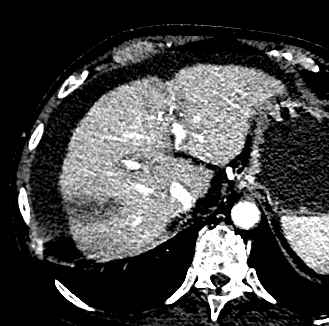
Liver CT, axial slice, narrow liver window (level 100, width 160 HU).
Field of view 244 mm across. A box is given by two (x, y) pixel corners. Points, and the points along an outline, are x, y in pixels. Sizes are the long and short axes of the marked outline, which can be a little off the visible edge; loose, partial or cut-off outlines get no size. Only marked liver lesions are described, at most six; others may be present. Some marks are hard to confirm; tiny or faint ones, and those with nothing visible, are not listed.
FINDINGS: Ovoid hypoattenuating mass in the right liver lobe, about 41 by 22 mm. It is hypoattenuating to the liver parenchyma by about 45 HU (80 versus 125 HU). Its outline runs through (82, 195) (101, 199) (113, 198) (120, 204) (119, 211) (118, 213) (107, 219) (89, 224) (81, 224) (72, 221) (67, 214) (66, 205) (74, 198).
Conclusion: Ovoid hypoattenuating mass in the right liver lobe, 4.1 cm on this slice.